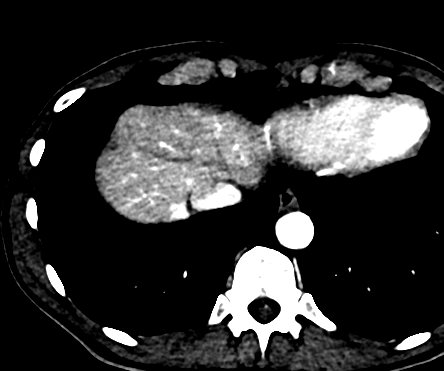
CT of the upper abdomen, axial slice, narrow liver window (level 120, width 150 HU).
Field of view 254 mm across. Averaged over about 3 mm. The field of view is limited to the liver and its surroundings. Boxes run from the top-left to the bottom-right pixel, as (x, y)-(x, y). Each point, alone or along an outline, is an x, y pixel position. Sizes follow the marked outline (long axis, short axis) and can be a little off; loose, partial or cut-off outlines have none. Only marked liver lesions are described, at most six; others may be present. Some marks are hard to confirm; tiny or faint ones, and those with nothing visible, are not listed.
Findings: Hyperattenuating focal lesion in the right lobe. Position: (179, 212).
IMPRESSION: Hyperattenuating focal lesion in the right lobe.